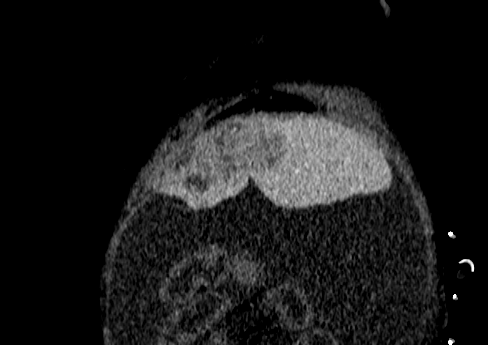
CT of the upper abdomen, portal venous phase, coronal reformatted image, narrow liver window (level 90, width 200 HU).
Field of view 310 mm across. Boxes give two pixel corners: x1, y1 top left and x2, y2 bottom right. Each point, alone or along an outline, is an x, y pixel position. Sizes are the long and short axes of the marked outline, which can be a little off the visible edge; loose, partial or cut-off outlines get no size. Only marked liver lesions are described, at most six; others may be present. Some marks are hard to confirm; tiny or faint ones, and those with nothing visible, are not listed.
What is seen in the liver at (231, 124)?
Hypoattenuating lesion in the left hepatic lobe.
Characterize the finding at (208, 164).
Large lobulated hypoattenuating mass in the left lobe. It is hypoattenuating to the liver parenchyma by about 20 HU (75 versus 95 HU). Its outline is notched, as when neighboring lesions touch.